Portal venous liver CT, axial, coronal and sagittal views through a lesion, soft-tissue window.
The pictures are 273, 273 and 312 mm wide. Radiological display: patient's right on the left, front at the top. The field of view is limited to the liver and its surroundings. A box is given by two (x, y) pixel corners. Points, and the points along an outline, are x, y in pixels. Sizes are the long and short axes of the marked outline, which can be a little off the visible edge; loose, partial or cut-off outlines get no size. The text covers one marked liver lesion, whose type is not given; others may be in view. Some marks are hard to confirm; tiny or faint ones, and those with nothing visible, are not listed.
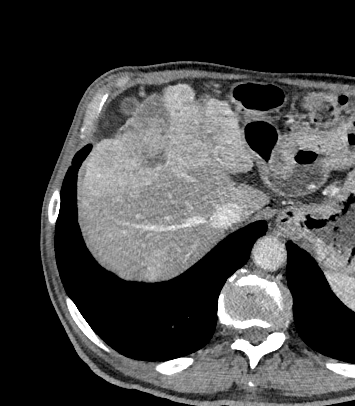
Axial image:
This slice shows an ovoid hypoattenuating mass in the liver, about 5.5 x 3.0 cm. Its attenuation is about 70 HU; the adjacent liver is about 100 HU. It enhances only in part, measuring from about 35 to 100 HU. Its bounding box is (128, 96)-(169, 167).
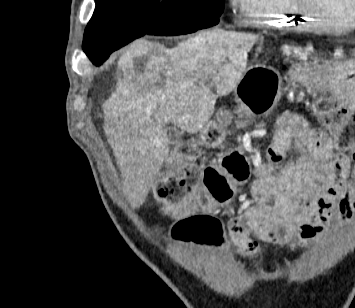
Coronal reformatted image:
Position: (150, 69).
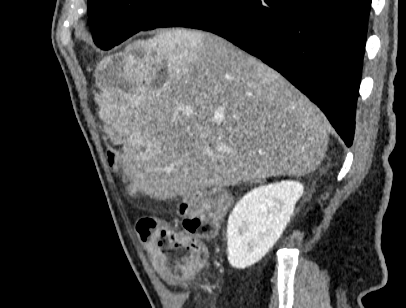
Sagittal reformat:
5.6 x 3.5 cm. Its bounding box is (97, 47)-(167, 98).
IMPRESSION: Ovoid hypoattenuating mass in the liver.